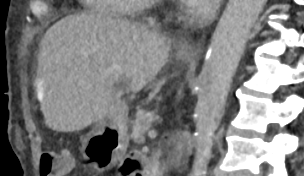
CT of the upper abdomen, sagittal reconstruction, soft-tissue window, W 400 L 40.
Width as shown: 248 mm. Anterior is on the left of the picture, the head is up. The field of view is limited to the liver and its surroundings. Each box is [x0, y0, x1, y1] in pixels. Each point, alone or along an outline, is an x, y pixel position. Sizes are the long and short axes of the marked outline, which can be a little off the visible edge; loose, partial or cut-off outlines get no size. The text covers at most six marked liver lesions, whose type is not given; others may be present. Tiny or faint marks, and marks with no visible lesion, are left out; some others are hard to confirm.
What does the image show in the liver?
Focal lesion in the liver.
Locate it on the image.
It lies at (122, 87).